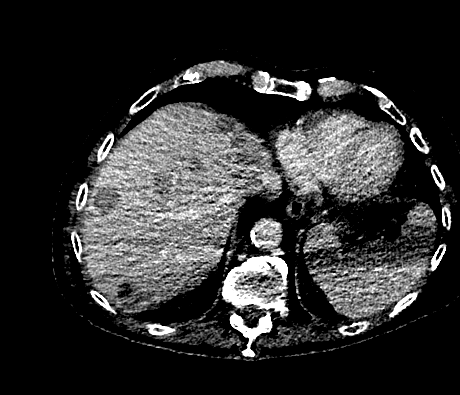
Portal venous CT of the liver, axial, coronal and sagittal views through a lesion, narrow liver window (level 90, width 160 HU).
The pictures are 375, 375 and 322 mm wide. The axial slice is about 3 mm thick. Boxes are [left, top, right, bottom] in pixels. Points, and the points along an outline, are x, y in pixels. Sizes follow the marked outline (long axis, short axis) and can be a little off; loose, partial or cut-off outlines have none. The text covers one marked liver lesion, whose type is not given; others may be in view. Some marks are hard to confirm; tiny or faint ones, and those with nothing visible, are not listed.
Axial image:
This slice shows a hypoattenuating focal lesion in the right lobe, about 23 x 20 mm. It measures about 80 HU against about 110 HU in the liver around it. Its outline runs through 99,189 113,189 118,194 117,201 110,209 105,212 99,210 92,202 92,197 94,193.
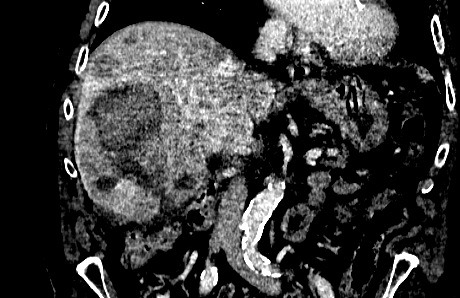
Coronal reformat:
23 x 20 mm. Its outline runs through 102,54 112,55 117,60 116,68 113,70 112,75 109,76 108,78 101,78 100,76 95,75 91,68 93,60 97,56.
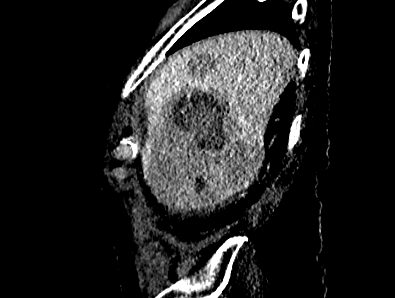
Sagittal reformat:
21 x 18 mm. Outline: 196,54 208,55 212,63 212,67 202,78 197,78 196,76 193,76 189,71 189,61.
Impression: The lesion has a longest axial diameter of 23 mm over all slices, spans 20 mm from top to bottom and holds about 4.2 mL.